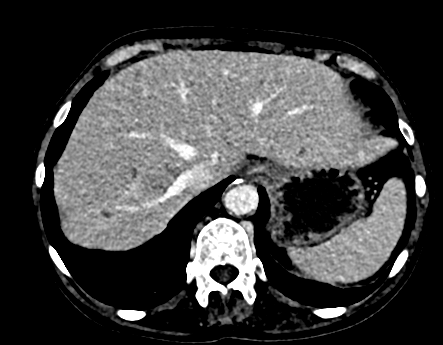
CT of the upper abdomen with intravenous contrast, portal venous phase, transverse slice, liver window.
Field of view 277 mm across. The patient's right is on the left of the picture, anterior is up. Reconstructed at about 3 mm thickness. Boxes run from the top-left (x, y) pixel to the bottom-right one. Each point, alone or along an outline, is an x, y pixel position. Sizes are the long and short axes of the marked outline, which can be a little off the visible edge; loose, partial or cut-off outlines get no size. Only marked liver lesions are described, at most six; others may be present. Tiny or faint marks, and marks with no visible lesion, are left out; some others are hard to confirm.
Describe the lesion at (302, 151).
Hypoattenuating focal lesion in the liver, about 0.3 cm. It is too small to characterize.
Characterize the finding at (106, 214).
Hypoattenuating lesion in the right lobe, about 0.4 cm. It is too small to characterize.